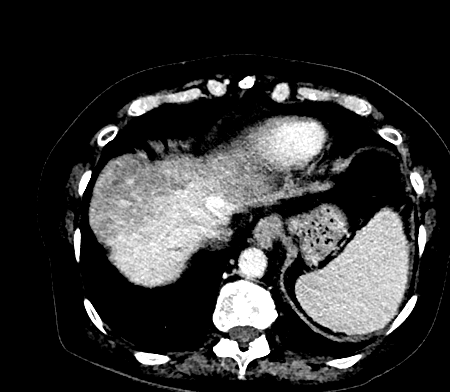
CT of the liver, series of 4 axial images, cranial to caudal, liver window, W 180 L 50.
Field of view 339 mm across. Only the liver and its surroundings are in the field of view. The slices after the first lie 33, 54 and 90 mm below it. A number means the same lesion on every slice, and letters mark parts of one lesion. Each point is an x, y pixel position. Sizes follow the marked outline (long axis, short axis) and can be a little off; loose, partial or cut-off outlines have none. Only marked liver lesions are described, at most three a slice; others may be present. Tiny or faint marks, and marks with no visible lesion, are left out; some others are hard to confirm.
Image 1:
(1) A large mildly hypoattenuating lesion is seen mostly in the right hepatic lobe. Its attenuation is about 60 HU; the adjacent liver is about 75 HU. It may consist of adjoining lesions. It lies at (123, 179).
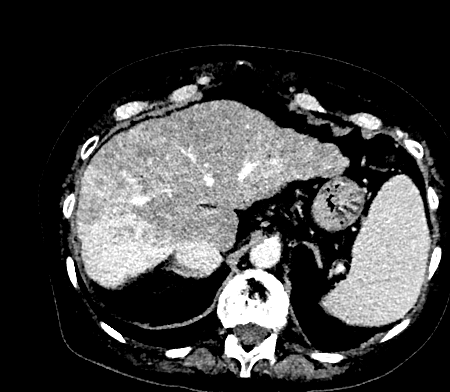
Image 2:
This slice shows at least two marked liver lesions. (2) Hypoattenuating lesion mainly in the right lobe, at (168, 218). (3) Mildly hypoattenuating lesion in the right liver lobe, at (93, 213). Lesion 2 is hypoattenuating to the liver parenchyma by about 20 HU (75 versus 95 HU).
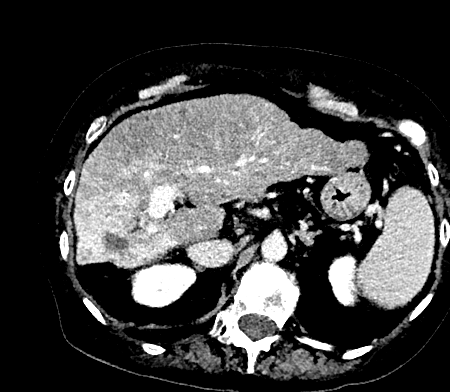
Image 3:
(4) There is a lobulated hypoattenuating focal lesion in the right hepatic lobe. It measures about 45 HU against about 100 HU in the liver around it. It may consist of adjoining lesions. Location on the image: (112, 242).
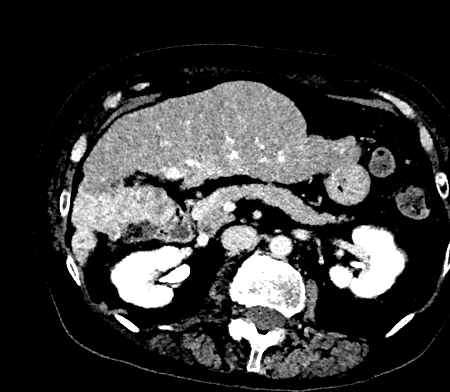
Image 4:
(5) Slightly hyperattenuating lesion in the right liver lobe. It is hyperattenuating to the liver parenchyma by about 10 HU (90 versus 80 HU). Position: (158, 210).
IMPRESSION: Five marked liver lesions are seen on these slices in the right lobe.